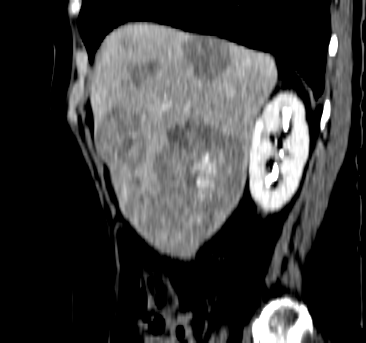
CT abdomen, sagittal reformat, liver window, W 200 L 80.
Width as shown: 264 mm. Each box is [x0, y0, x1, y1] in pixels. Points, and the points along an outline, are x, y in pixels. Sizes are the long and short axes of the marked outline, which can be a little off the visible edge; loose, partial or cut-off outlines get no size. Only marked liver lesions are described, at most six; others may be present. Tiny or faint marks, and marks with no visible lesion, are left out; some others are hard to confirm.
At least three marked liver lesions are seen on this plane. (1) Large mildly hypoattenuating mass lesion mostly in the right hepatic lobe, subcapsular, at (199, 171). (2) 3.7 x 3.3 cm hypoattenuating mass lesion in the liver, abutting the liver capsule, within [182, 35, 230, 82]. (3) Hypoattenuating lesion in the liver, at (137, 73). This plane passes near its edge. Lesion 1 measures about 80 HU against about 95 HU in the liver around it. Its outline is notched, as when neighboring lesions touch.